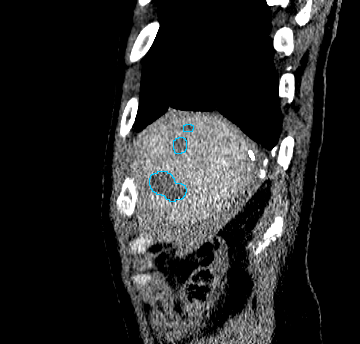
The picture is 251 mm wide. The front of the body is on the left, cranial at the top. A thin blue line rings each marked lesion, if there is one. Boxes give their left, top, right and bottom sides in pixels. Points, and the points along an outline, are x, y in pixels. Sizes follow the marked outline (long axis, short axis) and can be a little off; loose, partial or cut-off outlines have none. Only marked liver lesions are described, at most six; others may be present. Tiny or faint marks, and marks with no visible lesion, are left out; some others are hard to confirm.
CT of the upper abdomen, sagittal reformat, liver window.
On this image: Three marked liver lesions are seen on this plane. (1) Hypoattenuating focal lesion, 26 by 16 mm, in the right hepatic lobe, at (162, 183). (2) 11 by 9 mm hypoattenuating focal lesion in the right liver lobe, at (180, 144). (3) Hypoattenuating lesion, 6 mm, in the right liver lobe, at (188, 127). Lesion 3 is too small to characterize. Lesion 1 is hypoattenuating to the liver parenchyma by about 45 HU (45 versus 90 HU).
Conclusion: Three liver lesions in the right lobe, the largest 2.6 cm on this plane. All are hypoattenuating to the liver.